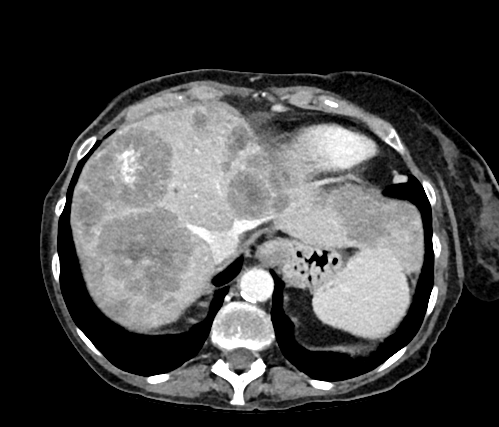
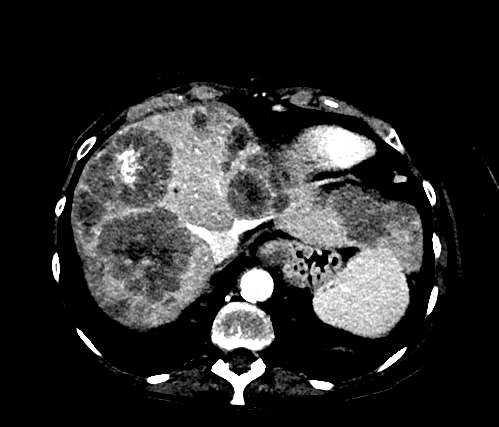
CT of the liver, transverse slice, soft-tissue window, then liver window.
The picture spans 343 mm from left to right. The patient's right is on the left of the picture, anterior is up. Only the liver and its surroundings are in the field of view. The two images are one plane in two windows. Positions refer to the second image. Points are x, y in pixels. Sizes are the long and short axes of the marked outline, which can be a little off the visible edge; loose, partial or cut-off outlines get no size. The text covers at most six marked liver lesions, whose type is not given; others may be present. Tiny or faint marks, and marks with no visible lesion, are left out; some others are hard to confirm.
Findings: This slice shows seven marked areas, which belong to two liver lesions. (1a) 122 by 69 mm hypoattenuating part mainly in the right lobe, at (146, 250). (1b) Hypoattenuating part, 53 by 45 mm, in the left lobe, at (260, 189). (1c) Hypoattenuating part in the left lobe, subcapsular, at (369, 219). (1d) Hypoattenuating part in the left liver lobe, at (237, 138). (1e) Hypoattenuating part, in the left hepatic lobe, at (201, 121). (1f) Hypoattenuating part, in the right lobe, toward the back, at (121, 303). Part 1a's attenuation is about 85 HU; the adjacent liver is about 130 HU. It is heterogeneous, ranging from about 60 to 135 HU.
Summary: Multiple liver lesions in both lobes, up to 12.2 cm here. All are hypoattenuating to the liver.